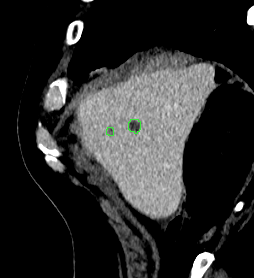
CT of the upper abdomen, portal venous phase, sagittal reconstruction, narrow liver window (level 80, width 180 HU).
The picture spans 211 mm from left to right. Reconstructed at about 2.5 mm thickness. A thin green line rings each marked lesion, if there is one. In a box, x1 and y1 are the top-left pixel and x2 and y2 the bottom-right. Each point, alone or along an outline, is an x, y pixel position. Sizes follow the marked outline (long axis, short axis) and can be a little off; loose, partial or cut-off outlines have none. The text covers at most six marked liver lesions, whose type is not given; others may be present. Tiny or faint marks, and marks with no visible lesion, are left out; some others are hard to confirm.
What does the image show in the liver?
This plane shows two marked liver lesions. (1) 11 x 10 mm hypoattenuating lesion in the right liver lobe, at (134, 125). (2) 6 mm hypoattenuating focal lesion in the right lobe, at (110, 131). Lesion 2 is too small to characterize.
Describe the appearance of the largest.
Lesion 1 is hypoattenuating to the liver parenchyma by about 65 HU (35 versus 100 HU). Its margin is well defined.